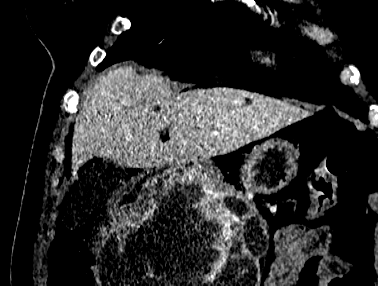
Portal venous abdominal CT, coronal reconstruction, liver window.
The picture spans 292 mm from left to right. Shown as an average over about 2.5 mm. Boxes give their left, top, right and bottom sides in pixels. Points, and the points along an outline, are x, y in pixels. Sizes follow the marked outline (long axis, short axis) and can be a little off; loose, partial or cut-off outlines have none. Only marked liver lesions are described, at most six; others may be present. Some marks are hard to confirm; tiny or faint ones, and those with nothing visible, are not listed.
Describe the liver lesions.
Two focal liver lesions are marked on this plane. (1) 8 mm hypoattenuating lesion in the left liver lobe, within left=244, top=97, right=252, bottom=105. (2) Hypoattenuating focal lesion, 6 mm, in the liver, within left=152, top=105, right=159, bottom=111. At this size, both are too small to characterize.